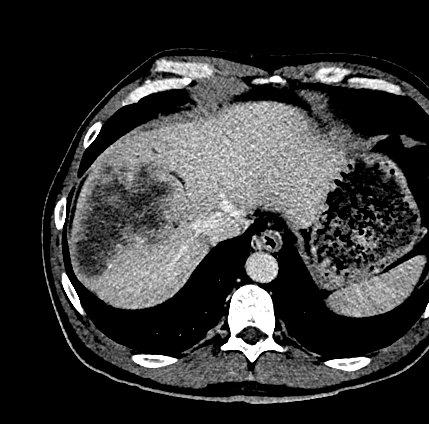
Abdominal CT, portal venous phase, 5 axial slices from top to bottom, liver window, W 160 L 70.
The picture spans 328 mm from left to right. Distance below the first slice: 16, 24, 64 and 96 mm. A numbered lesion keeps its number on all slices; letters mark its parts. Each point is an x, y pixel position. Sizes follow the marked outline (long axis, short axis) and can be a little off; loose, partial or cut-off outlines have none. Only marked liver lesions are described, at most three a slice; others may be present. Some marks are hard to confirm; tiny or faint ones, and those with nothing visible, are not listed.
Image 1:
(1) A lobulated hypoattenuating lesion is seen mostly in the right hepatic lobe; it measures about 10.3 x 7.3 cm overall on this slice. It measures about 35 HU against about 85 HU in the liver around it. It enhances only in part, measuring from about 10 to 75 HU.
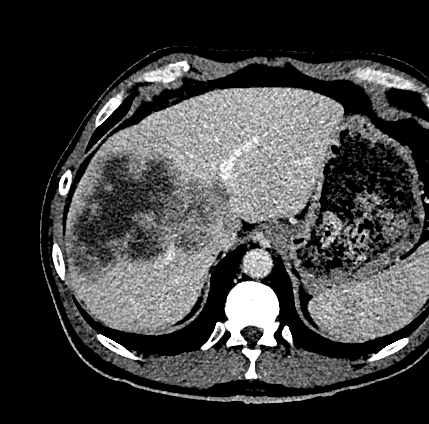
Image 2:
(1) This slice shows a lobulated hypoattenuating lesion mainly in the right lobe, about 13.4 x 8.8 cm overall. Its attenuation is about 40 HU; the adjacent liver is about 90 HU. It is partially enhancing, ranging from about 10 to 80 HU.
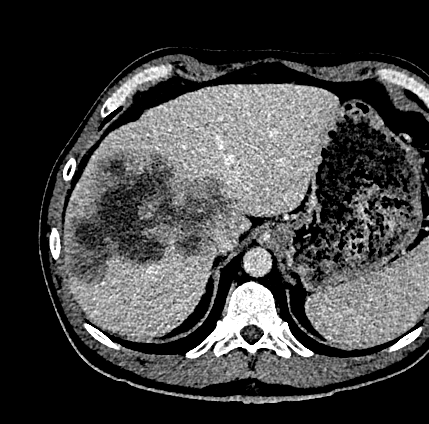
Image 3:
(1) Hypoattenuating mass mostly in the right hepatic lobe, about 14.0 x 8.8 cm overall. Its attenuation is about 45 HU; the adjacent liver is about 90 HU. It enhances only in part, measuring from about 10 to 80 HU.
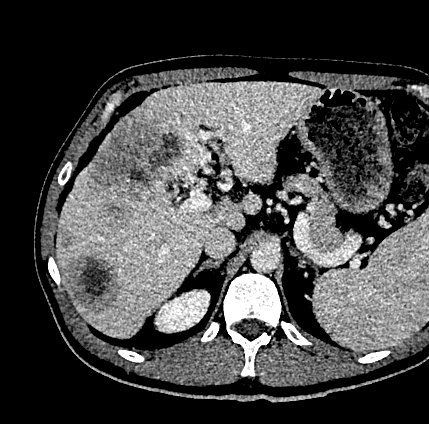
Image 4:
This slice shows four marked areas, which belong to three liver lesions. (1a) 7.5 x 5.4 cm hypoattenuating part mainly in the right lobe, at (132, 157). (2) Hypoattenuating, poorly enhancing lesion, 4.6 x 3.9 cm, in the right lobe, toward the back, at (93, 283). (1b) Hypoattenuating part in the right liver lobe, at (118, 210). Part 1a is hypoattenuating to the liver parenchyma by about 30 HU (60 versus 90 HU).
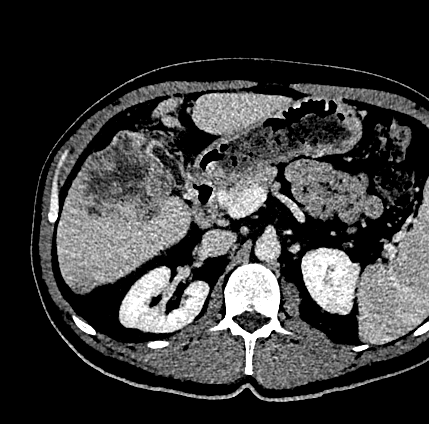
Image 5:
(1) There is a hypoattenuating mass mostly in the right hepatic lobe, subcapsular, measuring about 7.5 x 6.6 cm. It is hypoattenuating to the liver parenchyma by about 40 HU (50 versus 90 HU). It enhances only in part, measuring from about 20 to 85 HU.
Summary: Marked liver lesions in the right lobe; areas that are separate on one slice join above or below it.